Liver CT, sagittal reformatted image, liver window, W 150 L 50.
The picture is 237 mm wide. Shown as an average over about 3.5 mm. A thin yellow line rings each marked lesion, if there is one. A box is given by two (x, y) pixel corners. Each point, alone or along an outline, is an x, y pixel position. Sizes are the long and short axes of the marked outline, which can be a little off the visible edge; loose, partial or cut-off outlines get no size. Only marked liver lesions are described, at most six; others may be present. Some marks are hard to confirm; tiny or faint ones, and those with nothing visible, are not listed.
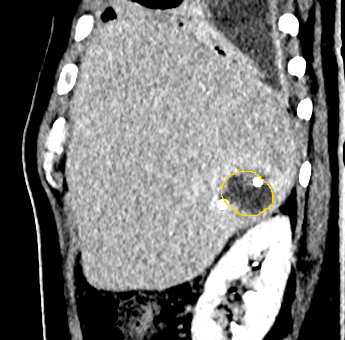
- Findings: Hypoattenuating lesion in the right hepatic lobe, posteriorly, about 36 x 29 mm.
- Appearance: It measures about 25 HU against about 90 HU in the liver around it. Its attenuation is heterogeneous, from about 5 to 90 HU. A markedly hyperattenuating focus of over 1000 HU lies within it at (258, 182).
- Impression: Hypoattenuating lesion, 3.6 cm, in the right hepatic lobe.